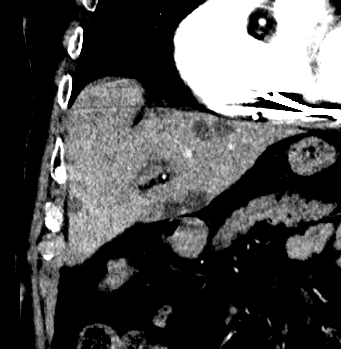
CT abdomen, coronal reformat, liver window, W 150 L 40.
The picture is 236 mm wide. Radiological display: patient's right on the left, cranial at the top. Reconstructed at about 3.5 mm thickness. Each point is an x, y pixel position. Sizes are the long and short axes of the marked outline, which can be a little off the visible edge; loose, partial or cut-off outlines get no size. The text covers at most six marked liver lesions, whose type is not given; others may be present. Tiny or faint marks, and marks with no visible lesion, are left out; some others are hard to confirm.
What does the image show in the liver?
This plane shows four marked areas, which belong to two liver lesions. (1a) Lobulated hypoattenuating part, in the liver, at (195, 199). Only its margin lies in this plane. (1b) Hypoattenuating part in the liver, at (220, 128). Only its margin lies in this plane. (2) Hypoattenuating lesion, 11 x 9 mm, in the right hepatic lobe, abutting the liver capsule, at (75, 205). (1c) Hypoattenuating part, in the liver, at (164, 164). This plane passes near its edge.
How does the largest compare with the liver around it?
Part 1a is hypoattenuating to the liver parenchyma by about 40 HU (5 versus 45 HU). It could be a cluster of lesions or two adjacent lesions that have merged.